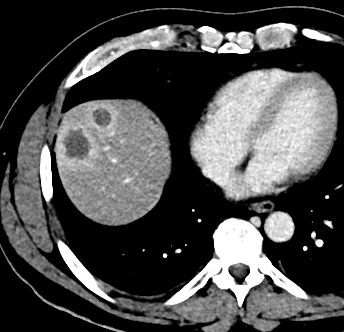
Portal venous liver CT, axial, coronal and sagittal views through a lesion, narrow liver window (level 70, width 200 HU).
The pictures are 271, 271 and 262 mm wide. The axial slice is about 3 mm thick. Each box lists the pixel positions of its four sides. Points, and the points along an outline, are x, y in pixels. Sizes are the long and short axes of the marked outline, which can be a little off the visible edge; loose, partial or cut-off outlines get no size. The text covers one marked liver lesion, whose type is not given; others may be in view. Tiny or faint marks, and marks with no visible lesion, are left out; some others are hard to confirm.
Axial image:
There is a poorly enhancing, hypoattenuating lesion in the right liver lobe, measuring about 15 x 13 mm. It is hypoattenuating to the liver parenchyma by about 45 HU (50 versus 95 HU). Its outline runs through (100, 108) (105, 109) (110, 116) (109, 122) (105, 125) (98, 124) (93, 117) (93, 112).
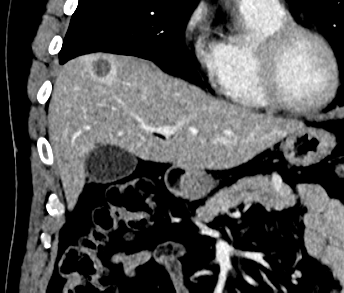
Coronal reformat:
15 x 14 mm. Its edge follows (99, 58) (103, 58) (104, 60) (106, 60) (110, 66) (108, 73) (102, 76) (97, 75) (93, 69) (93, 63).
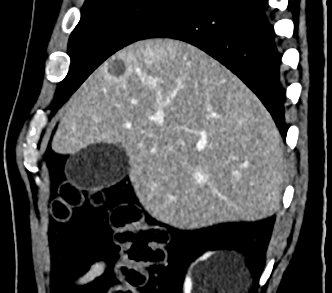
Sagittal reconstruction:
15 x 14 mm. Its edge follows (115, 58) (118, 58) (119, 60) (123, 61) (125, 65) (124, 73) (118, 76) (110, 74) (108, 70) (109, 62) (114, 60).
IMPRESSION: The lesion is 1.4 x 1.4 x 1.5 cm in extent (transverse x anteroposterior x craniocaudal), about 1.5 mL.